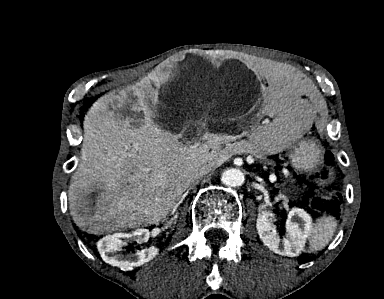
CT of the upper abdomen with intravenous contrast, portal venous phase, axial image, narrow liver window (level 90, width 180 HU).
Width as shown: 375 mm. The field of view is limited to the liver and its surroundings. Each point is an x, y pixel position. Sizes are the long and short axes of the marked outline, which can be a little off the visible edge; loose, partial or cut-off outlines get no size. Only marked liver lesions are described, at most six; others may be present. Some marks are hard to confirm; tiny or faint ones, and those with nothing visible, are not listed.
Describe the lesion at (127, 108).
Hypoattenuating mass lesion in the liver. It is hypoattenuating to the liver parenchyma by about 30 HU (70 versus 100 HU).
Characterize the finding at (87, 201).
Slightly hypoattenuating lesion in the right liver lobe. It is hypoattenuating to the liver parenchyma by about 15 HU (75 versus 90 HU).
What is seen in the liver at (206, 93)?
Hypoattenuating, poorly enhancing lesion mostly in the left hepatic lobe, about 110 x 88 mm. Its attenuation is about 35 HU; the adjacent liver is about 95 HU.